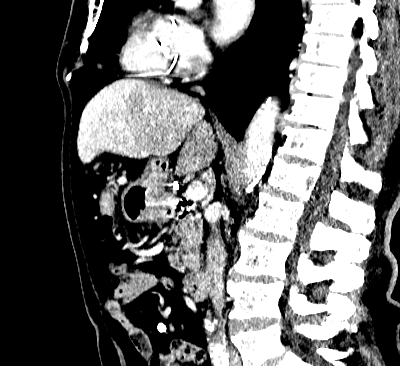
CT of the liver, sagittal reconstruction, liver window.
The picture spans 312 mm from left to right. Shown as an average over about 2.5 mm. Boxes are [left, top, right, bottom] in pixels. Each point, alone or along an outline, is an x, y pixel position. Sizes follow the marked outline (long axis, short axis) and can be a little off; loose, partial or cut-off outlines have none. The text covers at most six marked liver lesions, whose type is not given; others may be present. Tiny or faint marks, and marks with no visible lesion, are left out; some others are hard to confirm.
{"findings": "This plane shows a lesion in the left lobe.", "position": "It lies at (136, 103).", "impression": "Lesion in the left lobe."}